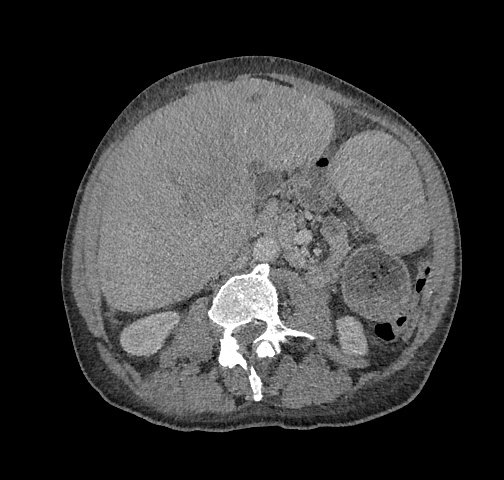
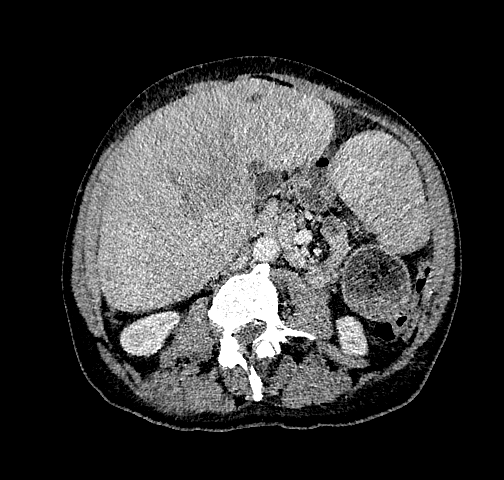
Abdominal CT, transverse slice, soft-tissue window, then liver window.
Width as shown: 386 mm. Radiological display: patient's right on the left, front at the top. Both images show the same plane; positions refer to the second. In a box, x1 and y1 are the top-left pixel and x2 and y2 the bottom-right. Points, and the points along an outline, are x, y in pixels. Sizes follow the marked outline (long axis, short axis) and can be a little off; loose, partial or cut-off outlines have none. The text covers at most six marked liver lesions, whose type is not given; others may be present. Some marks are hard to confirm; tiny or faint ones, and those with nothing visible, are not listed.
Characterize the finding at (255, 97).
Hypoattenuating focal lesion in the left hepatic lobe, about 8 mm. It is too small to characterize.
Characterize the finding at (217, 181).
Faintly hypoattenuating lesion mainly in the left lobe. Its attenuation is about 55 HU; the adjacent liver is about 65 HU.